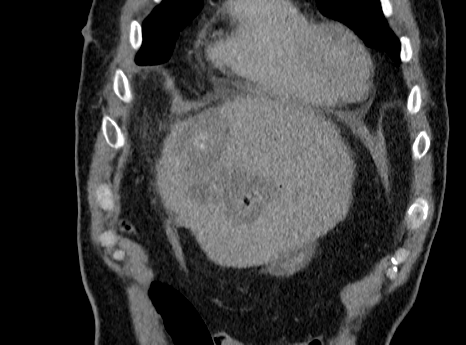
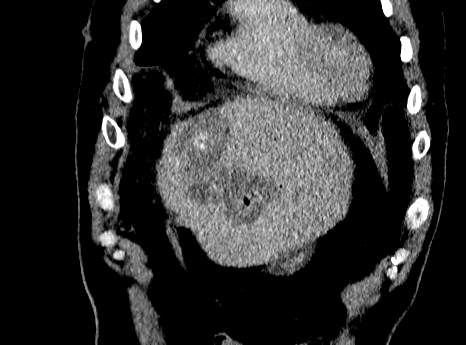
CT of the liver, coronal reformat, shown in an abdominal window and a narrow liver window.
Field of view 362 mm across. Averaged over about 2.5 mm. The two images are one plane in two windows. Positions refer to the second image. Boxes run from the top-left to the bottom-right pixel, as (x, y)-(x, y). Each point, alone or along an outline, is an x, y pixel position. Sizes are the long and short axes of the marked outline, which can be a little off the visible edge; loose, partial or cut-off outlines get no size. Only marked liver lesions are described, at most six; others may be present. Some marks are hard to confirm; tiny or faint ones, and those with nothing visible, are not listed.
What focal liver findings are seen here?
There is a hypoattenuating mass mostly in the left hepatic lobe, measuring about 9.3 x 5.4 cm overall.
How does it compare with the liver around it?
It is hypoattenuating to the liver parenchyma by about 20 HU (50 versus 70 HU). Its outline is notched, as when neighboring lesions touch.
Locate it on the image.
Outline: (206, 113) (217, 114) (228, 127) (219, 164) (261, 175) (277, 188) (276, 196) (252, 223) (234, 223) (220, 205) (200, 204) (190, 197) (193, 178) (182, 138) (189, 123).